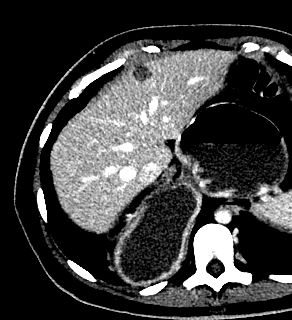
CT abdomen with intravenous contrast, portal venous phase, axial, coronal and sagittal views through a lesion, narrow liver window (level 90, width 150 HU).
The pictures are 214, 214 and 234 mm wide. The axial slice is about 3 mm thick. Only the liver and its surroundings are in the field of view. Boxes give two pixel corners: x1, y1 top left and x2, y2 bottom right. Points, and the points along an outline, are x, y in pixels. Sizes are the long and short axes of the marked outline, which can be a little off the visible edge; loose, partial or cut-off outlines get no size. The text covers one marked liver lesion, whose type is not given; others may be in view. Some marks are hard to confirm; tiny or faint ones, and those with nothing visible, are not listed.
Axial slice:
Rounded hypoattenuating, poorly enhancing focal lesion in the liver, about 14 x 12 mm. It is hypoattenuating to the liver parenchyma by about 55 HU (55 versus 110 HU). Its edge follows 136,65 145,66 149,70 150,75 142,81 137,80 132,73.
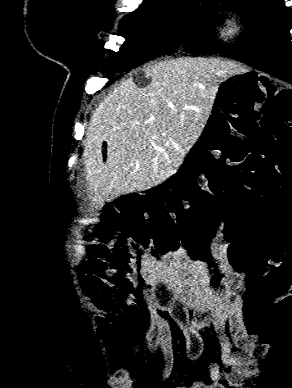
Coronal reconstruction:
15 x 12 mm. Its outline runs through 137,70 142,70 150,78 150,83 144,87 137,86 132,78 132,74.
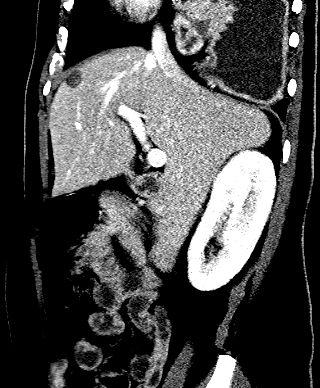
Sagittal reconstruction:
14 x 12 mm. Its outline runs through 71,70 77,70 81,76 80,82 75,87 70,87 65,82 65,76.
Summary: The lesion has a longest axial diameter of 14 mm over all slices, spans 13 mm from top to bottom and holds about 1.1 mL.